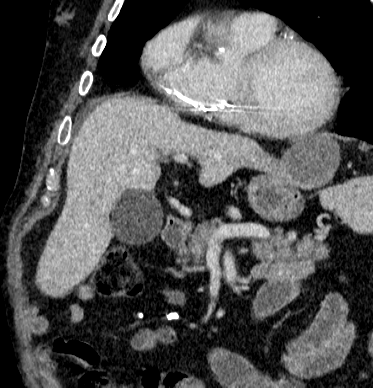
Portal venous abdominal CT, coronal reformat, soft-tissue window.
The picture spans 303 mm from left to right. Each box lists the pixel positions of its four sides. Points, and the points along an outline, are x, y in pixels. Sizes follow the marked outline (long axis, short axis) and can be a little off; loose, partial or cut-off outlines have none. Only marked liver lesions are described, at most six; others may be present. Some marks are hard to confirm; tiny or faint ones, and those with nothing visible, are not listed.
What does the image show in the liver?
A poorly enhancing, hypoattenuating lesion is seen in the left liver lobe; it measures about 52 x 41 mm on this plane.
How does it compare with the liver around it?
It measures about 45 HU against about 120 HU in the liver around it.
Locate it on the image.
Position: left=278, top=135, right=339, bottom=186.